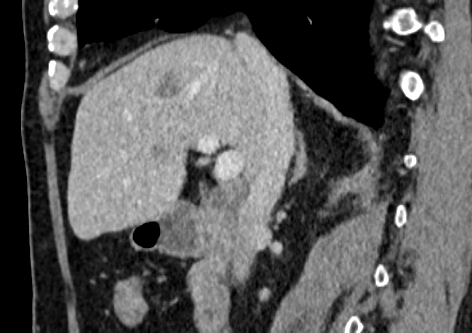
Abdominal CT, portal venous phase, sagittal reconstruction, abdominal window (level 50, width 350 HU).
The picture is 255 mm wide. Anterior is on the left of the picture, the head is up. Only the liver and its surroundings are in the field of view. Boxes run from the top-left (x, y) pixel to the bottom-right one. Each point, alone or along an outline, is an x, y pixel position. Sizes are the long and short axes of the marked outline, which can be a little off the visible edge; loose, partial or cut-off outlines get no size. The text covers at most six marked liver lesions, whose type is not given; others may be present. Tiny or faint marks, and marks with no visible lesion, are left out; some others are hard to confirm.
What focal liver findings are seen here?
This plane shows two marked liver lesions. (1) Poorly enhancing, hypoattenuating focal lesion, 15 by 12 mm, in the left hepatic lobe, within (157, 72) to (179, 97). (2) Hypoattenuating focal lesion in the left hepatic lobe, at (158, 151). Only its margin lies in this plane.
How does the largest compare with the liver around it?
Lesion 1's attenuation is about 50 HU; the adjacent liver is about 105 HU.